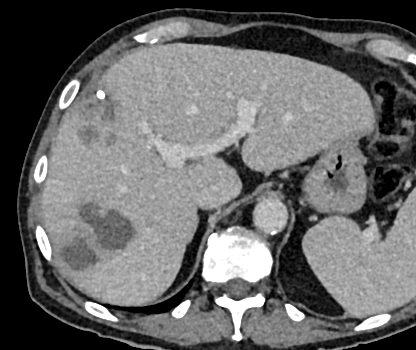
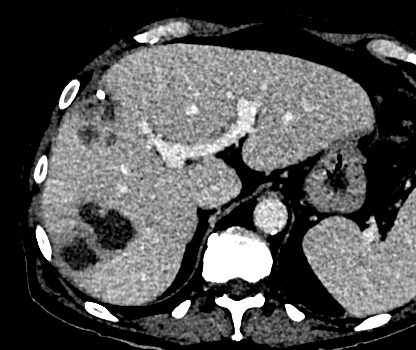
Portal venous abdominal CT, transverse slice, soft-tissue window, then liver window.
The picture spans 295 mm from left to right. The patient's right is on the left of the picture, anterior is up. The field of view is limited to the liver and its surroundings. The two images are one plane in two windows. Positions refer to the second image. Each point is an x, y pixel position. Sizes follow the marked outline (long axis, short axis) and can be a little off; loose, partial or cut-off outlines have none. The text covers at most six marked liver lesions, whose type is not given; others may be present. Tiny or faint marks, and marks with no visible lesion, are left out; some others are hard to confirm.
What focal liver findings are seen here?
Four focal liver lesions are marked on this slice. (1) Hypoattenuating mass in the right liver lobe, toward the back, at (108, 232). This slice passes near its lower end. (2) Hypoattenuating focal lesion in the right hepatic lobe, toward the front, at (105, 109). (3) 16 x 15 mm poorly enhancing, hypoattenuating lesion in the right liver lobe, at (88, 134). (4) Hypoattenuating lesion, 9 x 7 mm, in the right liver lobe, at (111, 139).
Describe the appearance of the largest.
Lesion 1 is hypoattenuating to the liver parenchyma by about 75 HU (30 versus 105 HU). It is partially enhancing, ranging from about 10 to 80 HU. It may consist of adjoining lesions.